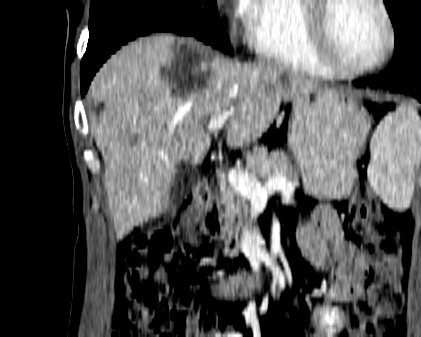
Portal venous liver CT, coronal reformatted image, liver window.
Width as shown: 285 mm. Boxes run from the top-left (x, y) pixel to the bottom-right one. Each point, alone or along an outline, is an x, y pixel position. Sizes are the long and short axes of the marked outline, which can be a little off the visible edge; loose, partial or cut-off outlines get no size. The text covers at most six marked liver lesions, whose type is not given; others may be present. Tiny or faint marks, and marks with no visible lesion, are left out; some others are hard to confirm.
Description: Four marked liver lesions are seen on this plane. (1) 40 by 36 mm poorly enhancing, hypoattenuating lesion in the liver, within (160, 40) to (212, 97). (2) Hypoattenuating lesion in the left hepatic lobe, at (283, 81). (3) Poorly enhancing, hypoattenuating focal lesion, 10 by 8 mm, in the right liver lobe, within (93, 102) to (104, 114). (4) Hypoattenuating lesion in the right hepatic lobe, at (131, 139). Lesion 1's attenuation is about 55 HU; the adjacent liver is about 115 HU.
Summary: Multiple liver lesions in both lobes. All are hypoattenuating to the liver.